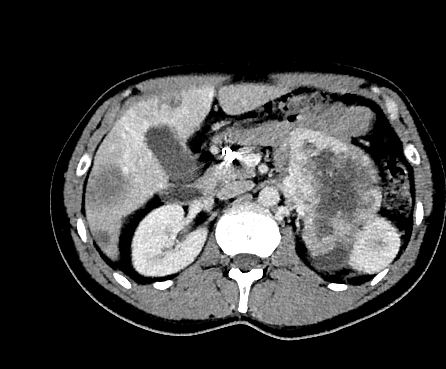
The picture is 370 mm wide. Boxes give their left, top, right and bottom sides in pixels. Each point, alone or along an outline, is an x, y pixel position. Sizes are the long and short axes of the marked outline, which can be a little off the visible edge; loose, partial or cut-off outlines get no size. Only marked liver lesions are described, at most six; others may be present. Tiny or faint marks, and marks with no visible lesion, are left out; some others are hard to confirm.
Abdominal CT with intravenous contrast, portal venous phase, axial slice, liver window, W 200 L 50.
Three focal liver lesions are marked on this slice. (1) 41 by 32 mm hypoattenuating, poorly enhancing lesion in the right lobe, abutting the liver capsule, within left=87, top=164, right=127, bottom=208. (2) Hypoattenuating, poorly enhancing focal lesion, 15 by 13 mm, in the right lobe, subcapsular, within left=94, top=230, right=111, bottom=245. (3) Oval poorly enhancing, hypoattenuating lesion, 16 by 12 mm, in the liver, within left=163, top=95, right=181, bottom=108. Lesion 1 is hypoattenuating to the liver parenchyma by about 30 HU (55 versus 85 HU).